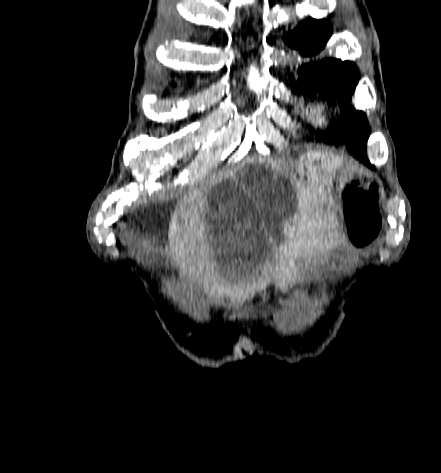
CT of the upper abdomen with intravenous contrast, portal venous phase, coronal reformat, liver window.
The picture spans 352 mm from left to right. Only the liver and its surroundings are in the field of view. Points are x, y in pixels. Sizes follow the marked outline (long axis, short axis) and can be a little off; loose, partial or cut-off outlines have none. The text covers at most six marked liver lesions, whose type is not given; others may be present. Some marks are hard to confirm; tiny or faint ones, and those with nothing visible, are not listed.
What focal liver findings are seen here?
A large poorly enhancing, hypoattenuating mass is seen in the left lobe.
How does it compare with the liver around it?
It measures about 40 HU against about 85 HU in the liver around it.
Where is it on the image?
Position: (245, 216).